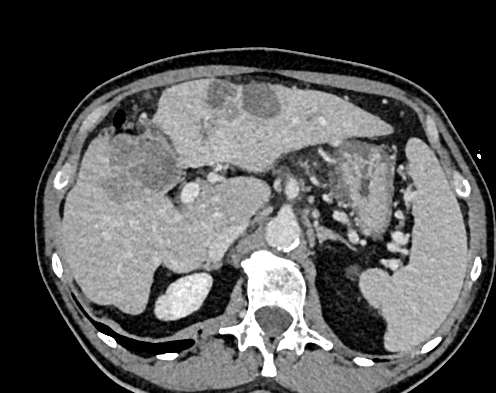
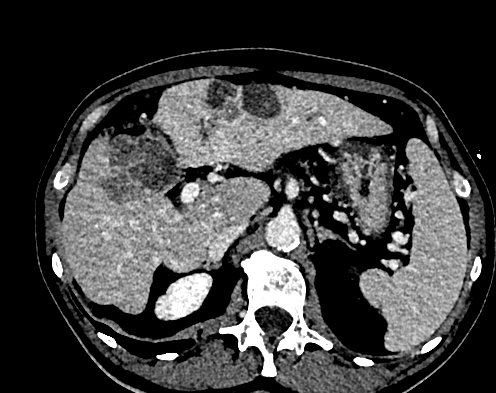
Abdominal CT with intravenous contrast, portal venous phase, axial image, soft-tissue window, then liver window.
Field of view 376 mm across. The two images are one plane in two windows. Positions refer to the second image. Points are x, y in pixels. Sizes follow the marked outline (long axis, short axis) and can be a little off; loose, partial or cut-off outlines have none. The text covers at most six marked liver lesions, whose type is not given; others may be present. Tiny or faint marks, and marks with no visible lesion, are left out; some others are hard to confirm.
On this image: One marked liver lesion appears as three separate parts on this slice. (1a) 6.2 x 4.8 cm hypoattenuating part mainly in the right lobe, at (148, 163). (1b) 3.3 x 2.6 cm hypoattenuating part in the left lobe, subcapsular, at (260, 100). (1c) 3.3 x 2.4 cm oval hypoattenuating part mostly in the left hepatic lobe, at (221, 95). Part 1a is hypoattenuating to the liver parenchyma by about 45 HU (60 versus 105 HU). It is partially enhancing, ranging from about 30 to 90 HU.